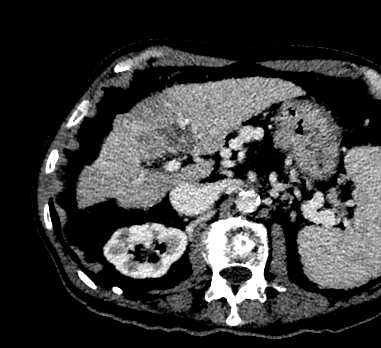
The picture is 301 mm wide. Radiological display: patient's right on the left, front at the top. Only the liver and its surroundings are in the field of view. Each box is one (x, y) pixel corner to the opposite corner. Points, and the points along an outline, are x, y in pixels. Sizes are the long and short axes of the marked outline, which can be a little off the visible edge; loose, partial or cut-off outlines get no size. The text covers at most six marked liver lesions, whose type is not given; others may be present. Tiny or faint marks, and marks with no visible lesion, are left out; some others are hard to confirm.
Portal venous liver CT, axial slice, liver window, W 180 L 80.
Description: A hypoattenuating lesion is seen in the liver. It is hypoattenuating to the liver parenchyma by about 20 HU (75 versus 95 HU). Location on the image: (157, 143).
Summary: Hypoattenuating lesion in the liver on this slice.